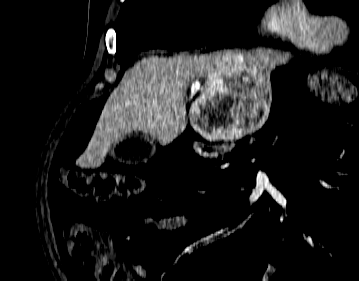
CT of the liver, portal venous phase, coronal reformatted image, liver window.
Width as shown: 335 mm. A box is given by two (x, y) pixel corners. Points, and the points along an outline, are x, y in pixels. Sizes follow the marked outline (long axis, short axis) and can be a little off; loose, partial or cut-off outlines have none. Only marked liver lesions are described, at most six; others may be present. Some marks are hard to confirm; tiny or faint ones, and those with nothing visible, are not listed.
Findings: A large hypoattenuating mass lesion is seen in the left lobe. It is hypoattenuating to the liver parenchyma by about 35 HU (90 versus 125 HU). It enhances unevenly, from about 50 to 120 HU. It lies at (241, 99).
Summary: Large hypoattenuating mass lesion in the left lobe on this plane.